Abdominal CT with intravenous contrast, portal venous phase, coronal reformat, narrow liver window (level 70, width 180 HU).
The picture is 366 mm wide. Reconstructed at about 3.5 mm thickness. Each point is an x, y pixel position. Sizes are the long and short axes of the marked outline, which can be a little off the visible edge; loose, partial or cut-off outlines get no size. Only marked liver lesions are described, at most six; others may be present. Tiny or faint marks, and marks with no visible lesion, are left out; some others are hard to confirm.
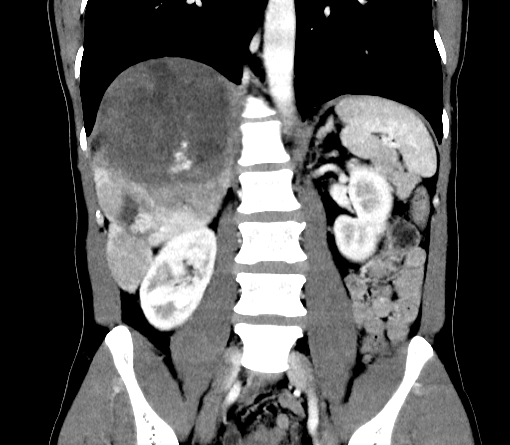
- Findings: This plane shows two marked liver lesions. (1) Large poorly enhancing, hypoattenuating mass, mainly in the right lobe, at (161, 113). (2) Poorly enhancing, hypoattenuating lesion, in the right hepatic lobe, at (131, 208).
- Appearance: Lesion 1 measures about 45 HU against about 85 HU in the liver around it.
- Impression: Two liver lesions in the right lobe on this plane.